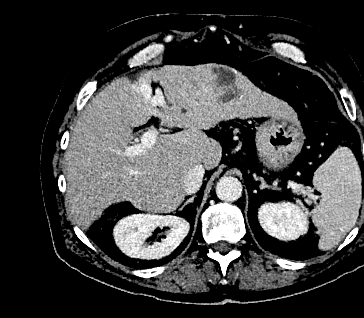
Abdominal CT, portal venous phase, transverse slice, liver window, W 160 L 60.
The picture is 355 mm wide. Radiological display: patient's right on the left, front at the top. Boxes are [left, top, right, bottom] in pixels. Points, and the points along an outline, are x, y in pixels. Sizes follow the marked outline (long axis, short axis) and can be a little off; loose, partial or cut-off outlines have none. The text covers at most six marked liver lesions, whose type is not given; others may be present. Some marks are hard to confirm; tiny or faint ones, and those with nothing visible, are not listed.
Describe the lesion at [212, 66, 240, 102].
Oval hypoattenuating, poorly enhancing lesion in the left liver lobe, about 38 x 23 mm. It measures about 40 HU against about 80 HU in the liver around it.
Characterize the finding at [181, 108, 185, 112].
Hypoattenuating lesion in the liver, about 5 mm. At this size it is too small to characterize.